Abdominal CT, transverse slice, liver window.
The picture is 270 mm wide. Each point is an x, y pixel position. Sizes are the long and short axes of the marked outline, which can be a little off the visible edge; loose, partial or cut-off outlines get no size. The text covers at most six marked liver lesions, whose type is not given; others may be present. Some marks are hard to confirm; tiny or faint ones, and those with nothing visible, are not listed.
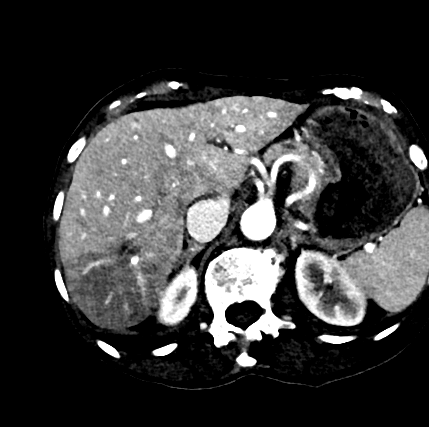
Findings: Rounded hypoattenuating focal lesion in the right liver lobe. It is larger on the slices above. It measures about 75 HU against about 120 HU in the liver around it. It lies at (125, 250).
Conclusion: Rounded hypoattenuating focal lesion in the right liver lobe on this slice.